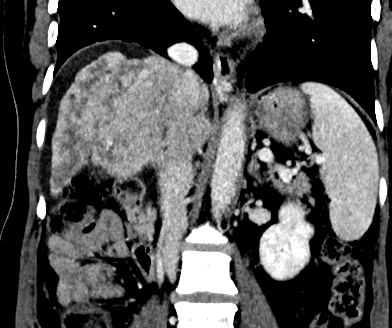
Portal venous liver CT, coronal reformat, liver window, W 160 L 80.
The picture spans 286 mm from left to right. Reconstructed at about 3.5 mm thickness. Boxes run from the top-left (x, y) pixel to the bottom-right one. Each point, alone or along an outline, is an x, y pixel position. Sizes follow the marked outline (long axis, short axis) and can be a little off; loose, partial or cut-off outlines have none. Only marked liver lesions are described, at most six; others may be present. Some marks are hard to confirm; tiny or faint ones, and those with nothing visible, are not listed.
Description: This plane shows at least two marked areas that join into one lesion outside it. (1a) Large hypoattenuating part in the right liver lobe, at (74, 114). (1b) Hypoattenuating part in the right liver lobe, at (125, 68). Part 1a measures about 75 HU against about 95 HU in the liver around it. It may consist of adjoining lesions.